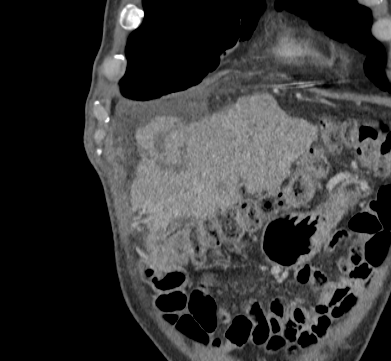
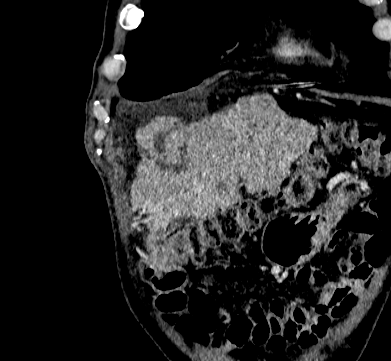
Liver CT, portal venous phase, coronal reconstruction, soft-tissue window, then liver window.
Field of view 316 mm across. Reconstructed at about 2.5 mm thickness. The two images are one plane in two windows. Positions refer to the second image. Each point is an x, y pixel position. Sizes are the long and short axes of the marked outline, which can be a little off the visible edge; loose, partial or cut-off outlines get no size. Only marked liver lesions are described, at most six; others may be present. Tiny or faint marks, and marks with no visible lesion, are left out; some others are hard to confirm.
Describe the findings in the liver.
Large lesion mostly in the left hepatic lobe.
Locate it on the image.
Location on the image: (255, 125).